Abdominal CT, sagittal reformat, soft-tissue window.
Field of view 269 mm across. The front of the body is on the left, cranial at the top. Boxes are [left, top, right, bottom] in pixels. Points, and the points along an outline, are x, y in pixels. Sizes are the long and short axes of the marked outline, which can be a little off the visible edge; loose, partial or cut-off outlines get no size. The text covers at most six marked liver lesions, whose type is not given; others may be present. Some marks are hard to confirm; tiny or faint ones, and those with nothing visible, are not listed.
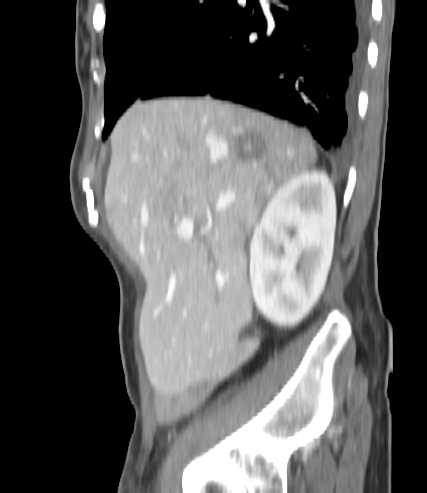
Description: A round hypoattenuating lesion is seen in the right lobe. This plane passes near its edge. It measures about 60 HU against about 110 HU in the liver around it. Location on the image: (247, 147).
Impression: Round hypoattenuating lesion in the right lobe on this plane.